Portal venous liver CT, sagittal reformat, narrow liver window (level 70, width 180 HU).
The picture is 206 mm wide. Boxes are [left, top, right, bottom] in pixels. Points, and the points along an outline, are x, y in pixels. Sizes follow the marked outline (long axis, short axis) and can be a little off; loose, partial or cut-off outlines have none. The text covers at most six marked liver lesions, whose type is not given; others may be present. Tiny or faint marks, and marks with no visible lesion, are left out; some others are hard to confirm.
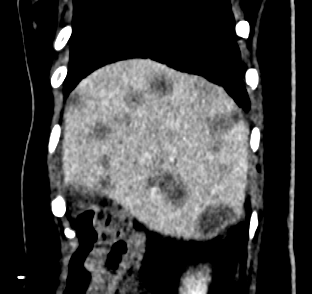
- Findings: There are ten marked areas on this plane; they are parts of eight liver lesions. (1a) Hypoattenuating part, in the right hepatic lobe, at (160, 179). (1b) 29 x 19 mm ovoid poorly enhancing, hypoattenuating part in the right hepatic lobe, posteriorly, subcapsular, within [196, 203, 237, 237]. (2a) Lobulated hypoattenuating part, in the right liver lobe, posteriorly, at (217, 125). (3) 15 x 14 mm hypoattenuating, poorly enhancing lesion in the right liver lobe, within [150, 74, 172, 94]. (4) Hypoattenuating, poorly enhancing lesion, 14 x 13 mm, in the right lobe, anteriorly, within [90, 121, 110, 140]. (5) Hypoattenuating, poorly enhancing lesion in the right hepatic lobe, toward the front, at (105, 183).
- Appearance: Part 1a measures about 55 HU against about 100 HU in the liver around it. It is partially enhancing, ranging from about 30 to 90 HU.
- Impression: Multiple liver lesions in the right lobe. All are hypoattenuating to the liver.